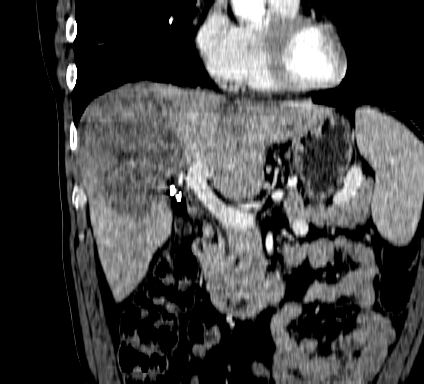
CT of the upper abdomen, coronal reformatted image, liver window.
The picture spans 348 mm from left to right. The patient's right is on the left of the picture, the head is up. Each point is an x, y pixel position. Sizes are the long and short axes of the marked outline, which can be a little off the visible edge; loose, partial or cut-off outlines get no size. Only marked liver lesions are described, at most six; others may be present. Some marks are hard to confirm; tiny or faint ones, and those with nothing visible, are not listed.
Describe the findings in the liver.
This plane shows two marked areas that join into one lesion outside it. (1a) Large lobulated hypoattenuating part, in the right liver lobe, at (145, 147). (1b) Hypoattenuating part in the liver, at (225, 111).
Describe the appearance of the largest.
Part 1a's attenuation is about 65 HU; the adjacent liver is about 95 HU. Its outline is notched, as when neighboring lesions touch.